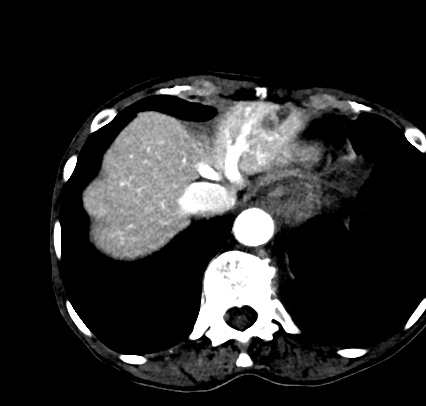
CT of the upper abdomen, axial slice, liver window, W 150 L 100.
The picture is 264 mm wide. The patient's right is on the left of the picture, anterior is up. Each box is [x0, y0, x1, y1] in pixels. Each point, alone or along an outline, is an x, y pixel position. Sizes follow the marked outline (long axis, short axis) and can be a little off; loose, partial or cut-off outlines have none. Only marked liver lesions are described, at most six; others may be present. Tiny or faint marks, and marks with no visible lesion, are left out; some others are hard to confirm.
FINDINGS: This slice shows a hypoattenuating lesion in the left liver lobe. It is hypoattenuating to the liver parenchyma by about 45 HU (90 versus 135 HU). Location on the image: (270, 122).
Conclusion: Hypoattenuating lesion in the left liver lobe.